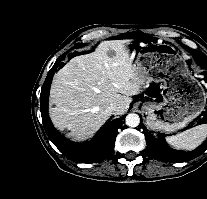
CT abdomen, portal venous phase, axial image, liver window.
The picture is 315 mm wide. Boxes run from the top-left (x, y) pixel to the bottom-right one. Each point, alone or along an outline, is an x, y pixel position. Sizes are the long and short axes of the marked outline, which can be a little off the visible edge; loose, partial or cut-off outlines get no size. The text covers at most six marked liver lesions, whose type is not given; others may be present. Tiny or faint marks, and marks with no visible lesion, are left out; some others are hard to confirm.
Description: Three marked liver lesions are seen on this slice. (1) Hypoattenuating lesion, 14 x 13 mm, in the left hepatic lobe, within (107, 50) to (115, 57). (2) 11 x 9 mm rounded poorly enhancing, hypoattenuating lesion in the right hepatic lobe, toward the back, within (63, 128) to (70, 133). (3) 8 mm hypoattenuating lesion in the right liver lobe, within (51, 104) to (55, 107). Lesion 3 is too small to characterize. Lesion 1 is hypoattenuating to the liver parenchyma by about 40 HU (80 versus 120 HU).
Conclusion: Three liver lesions in both lobes, the largest 1.4 cm on this slice. All are hypoattenuating to the liver.